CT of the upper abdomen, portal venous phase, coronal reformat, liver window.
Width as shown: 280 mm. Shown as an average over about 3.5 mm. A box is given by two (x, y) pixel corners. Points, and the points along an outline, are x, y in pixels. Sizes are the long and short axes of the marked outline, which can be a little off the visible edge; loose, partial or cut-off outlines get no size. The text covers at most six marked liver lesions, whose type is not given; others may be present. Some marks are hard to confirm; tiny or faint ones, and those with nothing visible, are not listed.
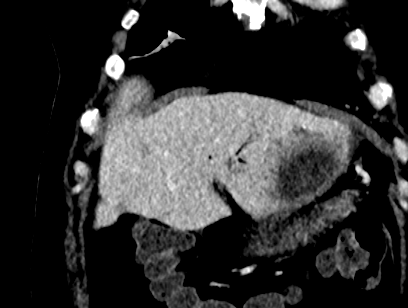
There is a hypoattenuating lesion in the left lobe, measuring about 60 x 43 mm. It is hypoattenuating to the liver parenchyma by about 65 HU (45 versus 110 HU). It enhances only in part, measuring from about 25 to 85 HU. Its outline runs through (303, 132) (306, 134) (322, 134) (327, 138) (334, 138) (339, 144) (340, 163) (328, 184) (320, 190) (298, 203) (284, 204) (275, 200) (269, 194) (274, 184) (277, 144) (292, 140) (297, 134) (302, 134).